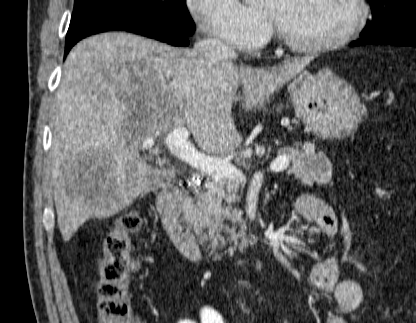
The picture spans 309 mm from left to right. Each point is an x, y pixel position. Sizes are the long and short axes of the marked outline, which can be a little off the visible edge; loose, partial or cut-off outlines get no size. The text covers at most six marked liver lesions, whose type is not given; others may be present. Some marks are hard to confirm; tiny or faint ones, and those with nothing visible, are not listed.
CT of the liver, portal venous phase, coronal reconstruction, soft-tissue window.
- Findings: One marked liver lesion appears as at least three separate parts on this plane. (1a) Hypoattenuating part, 69 by 54 mm, mainly in the right lobe, at (151, 106). (1b) Hypoattenuating, poorly enhancing part, 53 by 46 mm, in the right hepatic lobe, at (87, 177). (1c) Hypoattenuating part, in the right hepatic lobe, at (105, 93).
- Appearance: Part 1a is hypoattenuating to the liver parenchyma by about 35 HU (55 versus 90 HU). It enhances only in part, measuring from about 20 to 90 HU.